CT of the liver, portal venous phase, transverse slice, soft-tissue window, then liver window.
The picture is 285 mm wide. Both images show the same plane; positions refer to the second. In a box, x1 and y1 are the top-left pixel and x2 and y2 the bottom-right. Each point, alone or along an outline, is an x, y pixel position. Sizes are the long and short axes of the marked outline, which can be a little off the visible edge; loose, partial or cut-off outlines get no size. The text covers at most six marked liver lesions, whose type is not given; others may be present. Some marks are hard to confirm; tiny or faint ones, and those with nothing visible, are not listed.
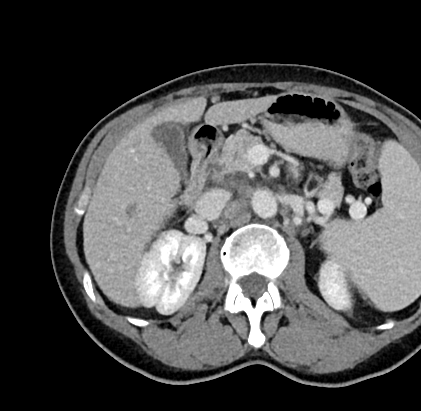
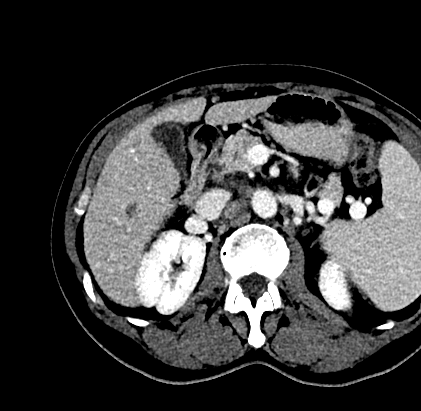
- Findings: There is a hypoattenuating lesion in the right lobe, measuring about 9 x 7 mm.
- Position: Its bounding box is x1=126 y1=204 x2=136 y2=216.
- Impression: Hypoattenuating lesion in the right lobe, 9 mm on this slice.